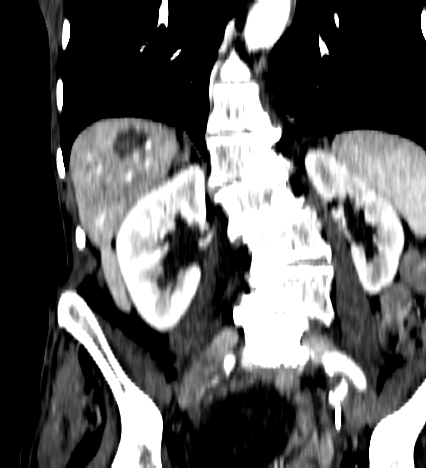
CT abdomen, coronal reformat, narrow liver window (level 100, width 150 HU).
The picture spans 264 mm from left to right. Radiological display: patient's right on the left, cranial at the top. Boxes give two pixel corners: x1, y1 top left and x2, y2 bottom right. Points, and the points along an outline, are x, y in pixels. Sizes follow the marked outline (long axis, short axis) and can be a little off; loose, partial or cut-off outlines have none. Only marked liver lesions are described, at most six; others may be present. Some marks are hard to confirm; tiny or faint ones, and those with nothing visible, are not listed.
A hypoattenuating lesion is seen in the right hepatic lobe; it measures about 24 by 19 mm on this plane. It measures about 65 HU against about 120 HU in the liver around it. Position: x1=113 y1=129 x2=146 y2=161.